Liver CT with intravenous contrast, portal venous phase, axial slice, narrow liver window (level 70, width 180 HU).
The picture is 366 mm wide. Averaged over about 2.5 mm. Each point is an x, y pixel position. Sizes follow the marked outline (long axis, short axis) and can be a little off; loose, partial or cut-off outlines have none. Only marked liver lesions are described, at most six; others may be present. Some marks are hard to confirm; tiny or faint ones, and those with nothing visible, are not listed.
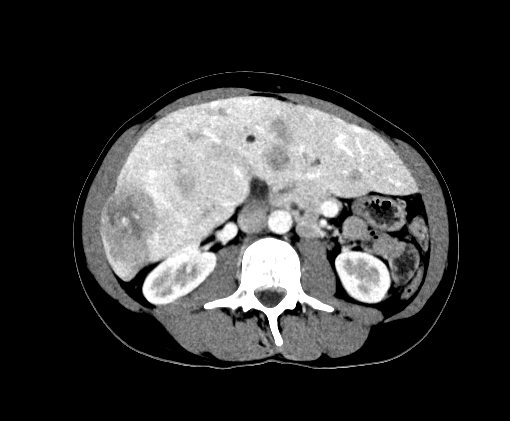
Findings: Four focal liver lesions are marked on this slice. (1) Mildly hypoattenuating lesion in the right liver lobe, at (133, 212). (2) Lobulated hypoattenuating mass lesion mostly in the left hepatic lobe, 37 by 17 mm overall, at (277, 158). (3) Hypoattenuating lesion, in the right liver lobe, at (185, 183). It is larger on the slices above. (4) 9 mm hypoattenuating lesion in the left lobe, at (354, 176). Lesion 1 measures about 85 HU against about 100 HU in the liver around it.
IMPRESSION: Multiple liver lesions in both lobes. All are hypoattenuating to the liver.